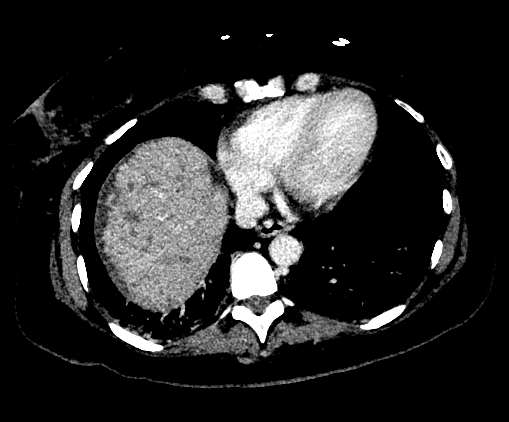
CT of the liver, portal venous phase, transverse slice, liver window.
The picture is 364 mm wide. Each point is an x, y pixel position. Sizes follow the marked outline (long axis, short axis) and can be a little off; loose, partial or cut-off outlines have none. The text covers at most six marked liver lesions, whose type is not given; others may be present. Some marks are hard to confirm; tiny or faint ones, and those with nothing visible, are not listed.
Description: Hypoattenuating focal lesion in the right lobe, about 5 mm. At this size it is too small to characterize. Position: (130, 185).
Conclusion: Hypoattenuating focal lesion in the right lobe, up to 5 mm here.